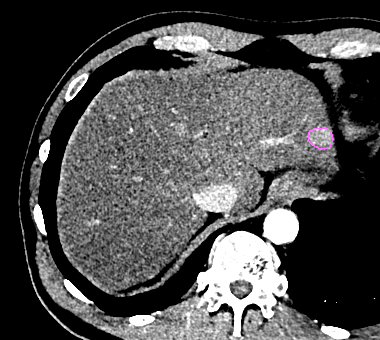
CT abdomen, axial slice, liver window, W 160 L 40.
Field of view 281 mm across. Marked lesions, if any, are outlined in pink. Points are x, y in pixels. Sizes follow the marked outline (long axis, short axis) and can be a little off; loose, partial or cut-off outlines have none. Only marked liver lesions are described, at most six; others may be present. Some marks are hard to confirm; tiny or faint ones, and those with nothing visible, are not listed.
- Findings: Focal lesion in the left lobe, subcapsular, about 1.8 x 1.4 cm.
- Impression: Focal lesion in the left lobe, 1.8 cm on this slice.